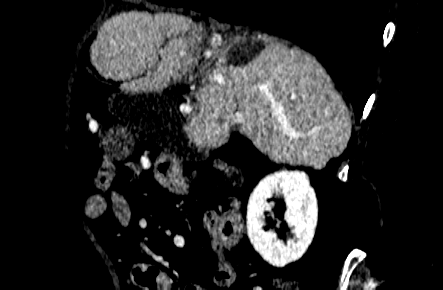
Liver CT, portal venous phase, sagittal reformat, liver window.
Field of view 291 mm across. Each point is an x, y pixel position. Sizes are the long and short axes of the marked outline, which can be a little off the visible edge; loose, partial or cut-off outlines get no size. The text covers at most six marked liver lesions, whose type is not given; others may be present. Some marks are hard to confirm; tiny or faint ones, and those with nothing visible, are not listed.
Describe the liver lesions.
Poorly enhancing, hypoattenuating focal lesion in the right liver lobe.
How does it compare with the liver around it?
It is hypoattenuating to the liver parenchyma by about 80 HU (50 versus 130 HU). It may consist of adjoining lesions.
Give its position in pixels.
Position: (245, 44).